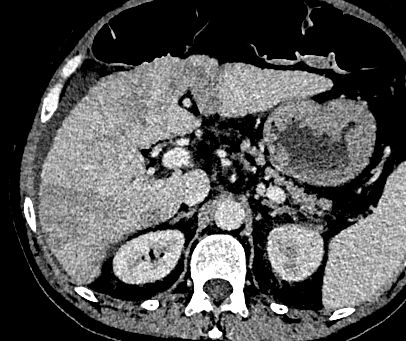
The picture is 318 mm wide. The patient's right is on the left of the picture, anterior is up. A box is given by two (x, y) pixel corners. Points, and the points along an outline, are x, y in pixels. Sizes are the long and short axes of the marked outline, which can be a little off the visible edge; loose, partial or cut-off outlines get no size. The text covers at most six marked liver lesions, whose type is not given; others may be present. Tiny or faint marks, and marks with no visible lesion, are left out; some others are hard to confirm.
CT abdomen with intravenous contrast, portal venous phase, transverse slice, liver window, W 160 L 50.
Findings: This slice shows at least three marked liver lesions. (1) Faintly hypoattenuating mass lesion, in the liver, at (138, 101). (2) Mildly hypoattenuating lesion, in the left liver lobe, at (203, 85). (3) 10 x 8 mm rounded mildly hypoattenuating focal lesion in the right lobe, within (148, 211)-(159, 221). Lesion 1 measures about 60 HU against about 70 HU in the liver around it. Its outline is notched, as when neighboring lesions touch.
IMPRESSION: Multiple liver lesions in both lobes. All are hypoattenuating to the liver.